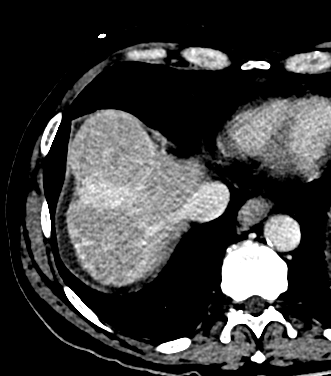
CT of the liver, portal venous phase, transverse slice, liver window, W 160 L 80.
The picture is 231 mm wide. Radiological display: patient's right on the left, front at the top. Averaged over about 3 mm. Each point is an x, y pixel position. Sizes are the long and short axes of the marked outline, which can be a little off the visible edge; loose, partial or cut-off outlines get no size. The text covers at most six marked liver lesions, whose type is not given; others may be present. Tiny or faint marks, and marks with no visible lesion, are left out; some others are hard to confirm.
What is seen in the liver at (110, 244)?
Oval slightly hypoattenuating mass in the right lobe, about 6.0 x 4.4 cm. It is hypoattenuating to the liver parenchyma by about 15 HU (95 versus 110 HU).
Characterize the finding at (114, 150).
Almost isoattenuating lesion in the right liver lobe.